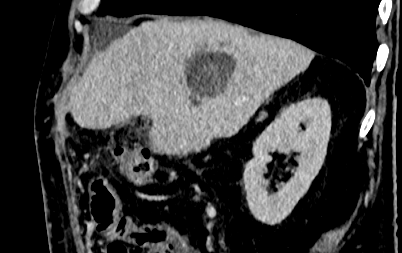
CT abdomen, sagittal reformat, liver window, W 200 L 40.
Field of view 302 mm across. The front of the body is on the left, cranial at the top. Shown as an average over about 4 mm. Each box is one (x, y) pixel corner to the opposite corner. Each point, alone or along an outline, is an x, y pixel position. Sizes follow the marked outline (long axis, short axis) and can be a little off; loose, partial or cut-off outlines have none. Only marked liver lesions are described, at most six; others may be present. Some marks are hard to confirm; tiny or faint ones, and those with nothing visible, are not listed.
Description: A hypoattenuating focal lesion is seen in the right hepatic lobe; it measures about 4.7 x 3.7 cm on this plane. Its attenuation is about 15 HU; the adjacent liver is about 70 HU. It is well circumscribed. Its edge follows 199,48 205,48 207,51 211,52 227,53 228,55 232,56 235,63 233,71 222,92 215,96 212,96 211,98 209,96 203,96 199,99 198,104 193,104 191,102 191,97 193,93 187,83 185,63 186,60.
IMPRESSION: Hypoattenuating focal lesion, 4.7 cm, in the right hepatic lobe.